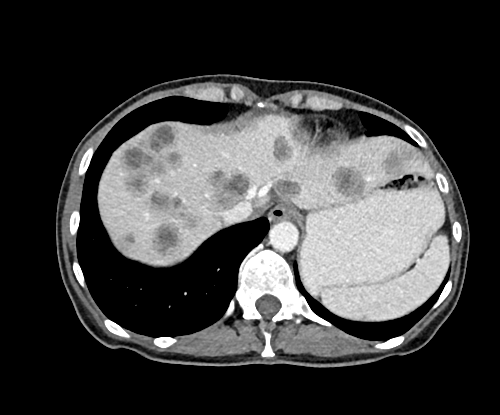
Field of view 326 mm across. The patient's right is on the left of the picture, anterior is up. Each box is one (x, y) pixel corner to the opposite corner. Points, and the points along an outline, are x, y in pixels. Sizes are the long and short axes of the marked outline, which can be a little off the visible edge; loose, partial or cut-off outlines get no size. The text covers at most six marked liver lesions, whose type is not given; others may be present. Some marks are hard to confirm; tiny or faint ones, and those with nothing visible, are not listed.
Portal venous abdominal CT, axial slice, abdominal window (level 50, width 350 HU).
On this image: Nine focal liver lesions are marked on this slice. (1) Lobulated hypoattenuating lesion mostly in the right hepatic lobe, abutting the liver capsule, 50 x 30 mm overall, within (121, 125) to (179, 192). (2) 27 x 22 mm hypoattenuating focal lesion in the liver, within (209, 171) to (249, 207). (3) Rounded hypoattenuating lesion, 24 x 20 mm, in the liver, within (333, 167) to (365, 198). (4) Round poorly enhancing, hypoattenuating focal lesion, 21 x 18 mm, in the right hepatic lobe, within (153, 224) to (180, 254). (5) Hypoattenuating lesion in the right liver lobe, 36 x 12 mm overall, outline 155,192 165,194 172,198 177,198 180,201 180,210 185,215 196,219 196,225 194,227 188,227 185,224 184,219 177,212 155,209 150,200 151,195. (6) Hypoattenuating focal lesion in the left liver lobe, at (391, 163). Lesion 1 measures about 70 HU against about 135 HU in the liver around it. It enhances only in part, measuring from about 25 to 110 HU. It may consist of adjoining lesions.
Impression: Multiple liver lesions in both lobes, up to 5.0 cm here. All are hypoattenuating to the liver.